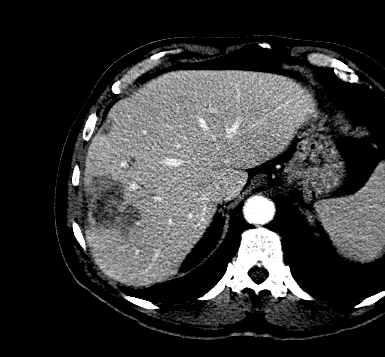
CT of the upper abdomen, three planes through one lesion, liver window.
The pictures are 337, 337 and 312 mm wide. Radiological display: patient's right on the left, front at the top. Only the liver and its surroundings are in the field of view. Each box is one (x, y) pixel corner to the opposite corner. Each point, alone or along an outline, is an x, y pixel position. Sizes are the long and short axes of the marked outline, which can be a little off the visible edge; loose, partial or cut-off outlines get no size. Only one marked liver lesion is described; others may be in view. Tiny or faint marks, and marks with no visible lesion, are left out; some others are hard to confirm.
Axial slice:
An oval hypoattenuating lesion is seen in the right liver lobe, anteriorly; it measures about 1.3 x 0.8 cm on this slice. It measures about 80 HU against about 115 HU in the liver around it. It lies within (101, 122) to (112, 134).
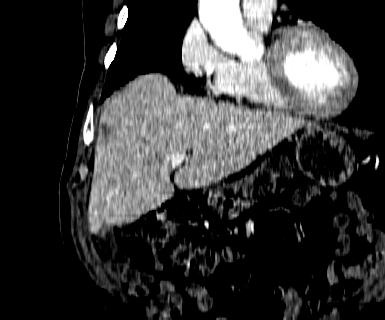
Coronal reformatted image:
1.0 x 0.8 cm. Position: (101, 126) to (110, 136).
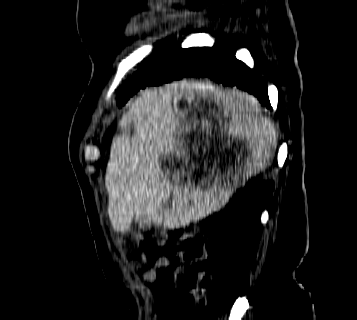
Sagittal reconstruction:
1.0 x 1.0 cm. Its bounding box is (123, 126) to (134, 136).
Summary: The lesion has a longest axial diameter of 13 mm over all slices, spans 10 mm from top to bottom and holds about 0.47 mL.